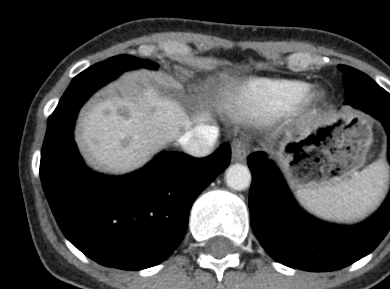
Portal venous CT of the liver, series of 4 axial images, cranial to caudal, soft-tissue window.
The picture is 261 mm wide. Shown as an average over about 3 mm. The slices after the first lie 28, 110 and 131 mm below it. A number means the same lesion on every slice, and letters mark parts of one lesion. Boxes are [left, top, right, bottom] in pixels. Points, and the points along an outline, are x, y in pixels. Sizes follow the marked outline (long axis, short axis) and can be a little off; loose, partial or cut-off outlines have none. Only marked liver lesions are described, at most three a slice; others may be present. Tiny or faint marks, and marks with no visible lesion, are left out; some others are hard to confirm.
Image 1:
Four marked liver lesions are seen on this slice. (1) Ovoid hypoattenuating lesion, 11 by 8 mm, in the right liver lobe, within [116, 106, 130, 118]. (2) Hypoattenuating lesion, 7 mm, in the right hepatic lobe, within [121, 138, 130, 146]. (3) Hypoattenuating lesion, 5 mm, in the right hepatic lobe, within [103, 109, 110, 115]. Lesion 3 is too small to characterize. Lesion 1 measures about 70 HU against about 125 HU in the liver around it.
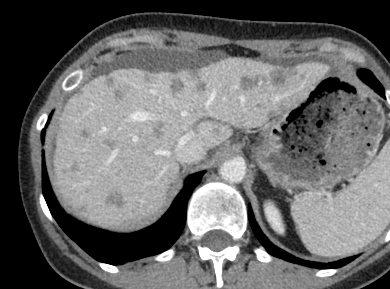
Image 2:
At least nine marked liver lesions are seen on this slice. (4) Hypoattenuating mass, in the left lobe, at (262, 83). (5) Round hypoattenuating lesion, 12 by 10 mm, in the right hepatic lobe, posteriorly, within [107, 191, 123, 206]. (6) 10 by 9 mm rounded hypoattenuating lesion in the liver, within [170, 78, 183, 92]. Lesion 4's attenuation is about 80 HU; the adjacent liver is about 125 HU.
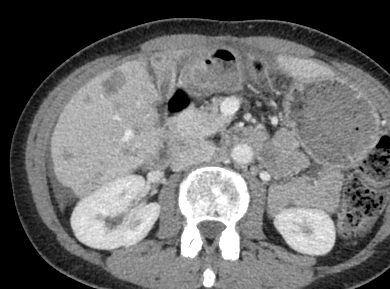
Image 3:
This slice shows at least three marked liver lesions. (7) Ovoid hypoattenuating lesion, 19 by 13 mm, in the right lobe, toward the front, within [102, 71, 125, 96]. (8) 6 mm hypoattenuating lesion in the right liver lobe, within [63, 152, 71, 158]. (9) Hypoattenuating lesion, 4 mm, in the right liver lobe, anteriorly, within [84, 97, 90, 102]. Lesions 8 and 9 are too small to characterize. Lesion 7's attenuation is about 65 HU; the adjacent liver is about 120 HU. It is well defined.
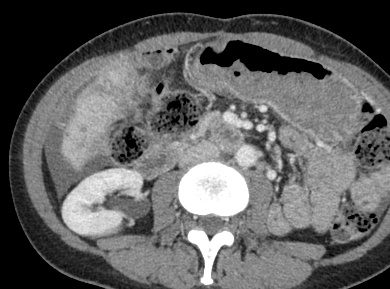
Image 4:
This slice shows two marked liver lesions. (10) Hypoattenuating focal lesion, in the right liver lobe, anteriorly, at (102, 88). (11) Hypoattenuating focal lesion, 4 mm, in the right liver lobe, within [80, 126, 86, 131]. Lesion 11 is too small to characterize. Lesion 10 measures about 80 HU against about 115 HU in the liver around it.
Summary: More than 15 liver lesions are marked in the scan in both lobes.